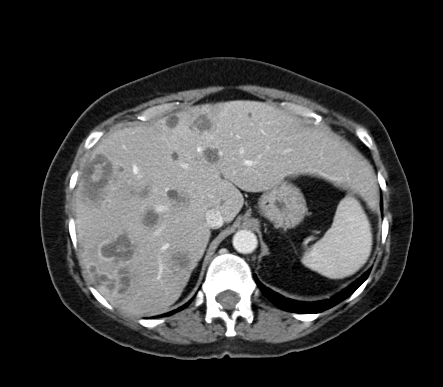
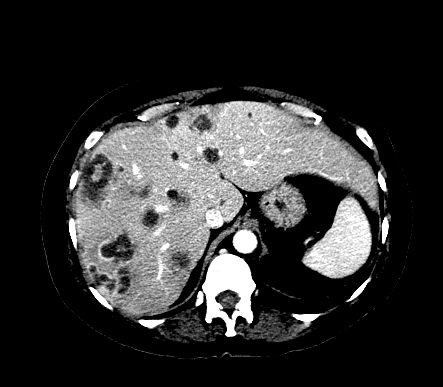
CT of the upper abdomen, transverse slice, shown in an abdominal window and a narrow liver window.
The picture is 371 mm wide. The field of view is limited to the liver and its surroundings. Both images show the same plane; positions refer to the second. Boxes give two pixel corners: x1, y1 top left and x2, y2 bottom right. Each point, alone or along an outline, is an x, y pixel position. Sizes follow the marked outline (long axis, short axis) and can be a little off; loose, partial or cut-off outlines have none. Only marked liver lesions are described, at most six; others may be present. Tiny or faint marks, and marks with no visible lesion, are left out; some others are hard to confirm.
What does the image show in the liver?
There are at least ten marked areas on this slice; they are parts of at least nine liver lesions. (1) Large hypoattenuating mass in the right lobe, at (97, 176). (2a) Lobulated hypoattenuating part, 37 x 22 mm overall, in the right liver lobe, toward the back, within x1=91 y1=267 x2=133 y2=292. (2b) Hypoattenuating part, 30 x 24 mm, in the right lobe, toward the back, within x1=101 y1=233 x2=135 y2=262. (3) Hypoattenuating lesion, in the liver, at (180, 262). (4) 19 x 15 mm hypoattenuating lesion in the left lobe, within x1=190 y1=114 x2=212 y2=131. (5) Hypoattenuating lesion, 20 x 13 mm, in the liver, within x1=168 y1=190 x2=189 y2=207.
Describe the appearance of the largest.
Lesion 1's attenuation is about 50 HU; the adjacent liver is about 105 HU. It is heterogeneous, ranging from about 20 to 95 HU. It may consist of adjoining lesions.